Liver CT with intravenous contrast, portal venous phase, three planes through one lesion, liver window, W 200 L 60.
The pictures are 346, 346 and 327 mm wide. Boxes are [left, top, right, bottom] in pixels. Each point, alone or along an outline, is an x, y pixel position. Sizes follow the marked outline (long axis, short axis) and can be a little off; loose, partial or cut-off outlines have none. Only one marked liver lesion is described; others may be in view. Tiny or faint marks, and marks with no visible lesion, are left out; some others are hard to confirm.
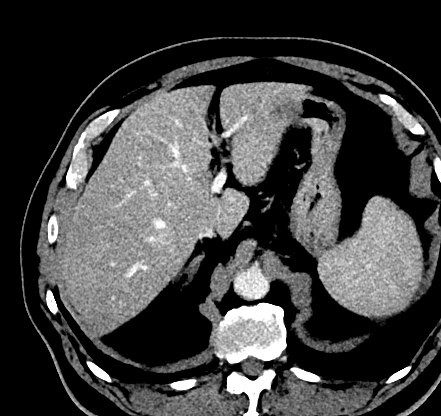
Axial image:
A hypoattenuating focal lesion is seen in the left lobe. It measures about 50 HU against about 80 HU in the liver around it. Location on the image: (283, 112).
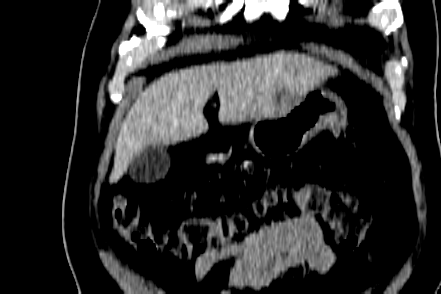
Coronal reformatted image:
It lies at (281, 97).
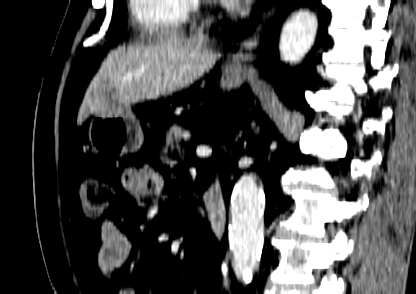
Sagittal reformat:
Location on the image: (113, 103).
Summary: Hypoattenuating focal lesion in the left lobe.